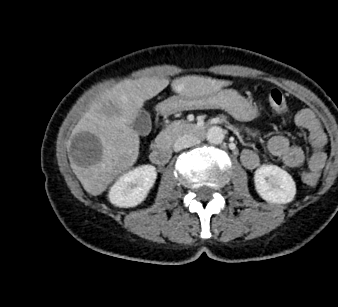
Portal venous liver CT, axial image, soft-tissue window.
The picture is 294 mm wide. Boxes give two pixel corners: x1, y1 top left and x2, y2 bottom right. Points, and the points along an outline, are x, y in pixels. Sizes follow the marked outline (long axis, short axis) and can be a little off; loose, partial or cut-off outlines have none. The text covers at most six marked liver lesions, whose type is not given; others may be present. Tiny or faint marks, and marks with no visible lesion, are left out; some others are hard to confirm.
FINDINGS: Two focal liver lesions are marked on this slice. (1) Round hypoattenuating lesion, 3.2 x 3.0 cm, in the right hepatic lobe, within x1=70 y1=131 x2=102 y2=167. (2) Hypoattenuating lesion in the right liver lobe, anteriorly, at (110, 109). It is larger on the slices above. Lesion 1's attenuation is about 35 HU; the adjacent liver is about 100 HU. It is well circumscribed.
IMPRESSION: Multiple liver lesions in the right lobe, up to 3.2 cm here.